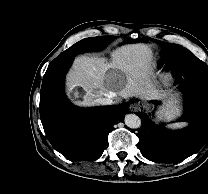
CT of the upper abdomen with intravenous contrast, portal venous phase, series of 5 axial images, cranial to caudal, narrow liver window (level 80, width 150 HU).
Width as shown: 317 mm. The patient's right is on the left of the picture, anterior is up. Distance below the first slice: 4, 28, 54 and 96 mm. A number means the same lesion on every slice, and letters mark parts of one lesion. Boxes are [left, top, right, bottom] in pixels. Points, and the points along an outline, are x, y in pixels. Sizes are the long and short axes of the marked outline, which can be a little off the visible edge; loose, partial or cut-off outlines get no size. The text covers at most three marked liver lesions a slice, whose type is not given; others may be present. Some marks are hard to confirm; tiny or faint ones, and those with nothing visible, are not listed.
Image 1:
This slice shows at least two marked liver lesions. (1) Round hypoattenuating lesion, 39 by 38 mm, mainly in the left lobe, within [103, 68, 126, 91]. (2) 25 by 25 mm rounded poorly enhancing, hypoattenuating lesion mainly in the right lobe, within [70, 86, 85, 101]. Lesion 1's attenuation is about 70 HU; the adjacent liver is about 100 HU.
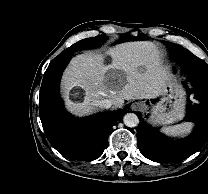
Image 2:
This slice shows four marked liver lesions. (1) Round hypoattenuating mass, 38 by 37 mm, mostly in the left hepatic lobe, within [103, 68, 126, 90]. (2) Rounded hypoattenuating focal lesion, 27 by 26 mm, mainly in the right lobe, within [69, 86, 85, 102]. (3) Round hypoattenuating lesion, 17 by 14 mm, in the left hepatic lobe, within [103, 55, 111, 65]. Lesion 1 measures about 65 HU against about 95 HU in the liver around it.
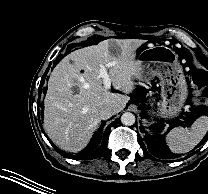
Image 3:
Four focal liver lesions are marked on this slice. (4) 29 by 21 mm oval hypoattenuating focal lesion in the left lobe, within [108, 40, 121, 57]. (5) Round poorly enhancing, hypoattenuating focal lesion, 14 by 12 mm, in the right hepatic lobe, within [71, 86, 79, 93]. (6) Hypoattenuating focal lesion, 6 mm, in the liver, within [70, 60, 73, 63]. Lesion 6 is too small to characterize. Lesion 4 measures about 70 HU against about 95 HU in the liver around it.
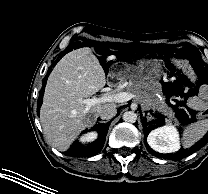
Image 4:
(7) Rounded hypoattenuating focal lesion in the right hepatic lobe, about 23 by 20 mm. It is hypoattenuating to the liver parenchyma by about 20 HU (70 versus 90 HU). It lies within [82, 112, 95, 125].
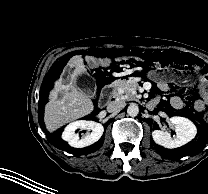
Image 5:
This slice shows at least two marked liver lesions. (8) 31 by 19 mm ovoid hypoattenuating, poorly enhancing lesion in the right hepatic lobe, within [61, 66, 74, 84]. (9) Ovoid hypoattenuating focal lesion in the right liver lobe, at (60, 95). This slice passes near its upper end. Lesion 8 is hypoattenuating to the liver parenchyma by about 35 HU (60 versus 95 HU).
IMPRESSION: The scan holds more than 15 marked liver lesions in both lobes. The largest spans 37 mm transverse, 38 mm anteroposterior and 28 mm craniocaudal, volume about 20 mL.